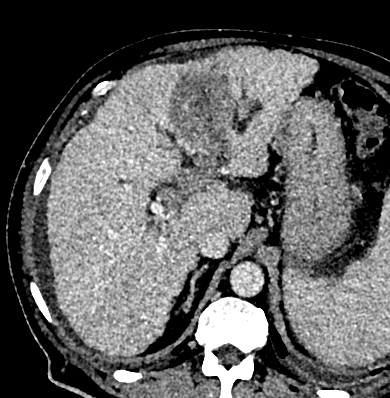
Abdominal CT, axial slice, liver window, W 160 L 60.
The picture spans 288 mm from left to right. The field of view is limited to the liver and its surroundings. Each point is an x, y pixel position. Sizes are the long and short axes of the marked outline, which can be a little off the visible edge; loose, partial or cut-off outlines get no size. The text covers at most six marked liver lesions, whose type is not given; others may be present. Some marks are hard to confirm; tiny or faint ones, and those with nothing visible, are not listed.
Description: This slice shows a large hypoattenuating lesion in the left hepatic lobe. It is hypoattenuating to the liver parenchyma by about 25 HU (55 versus 80 HU). Position: (204, 110).
IMPRESSION: Large hypoattenuating lesion in the left hepatic lobe on this slice.